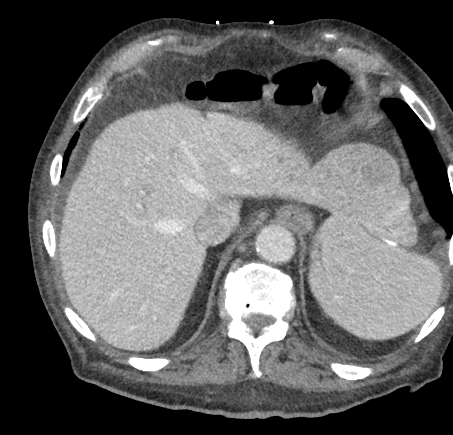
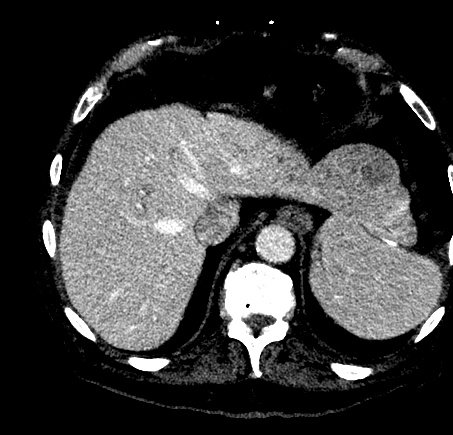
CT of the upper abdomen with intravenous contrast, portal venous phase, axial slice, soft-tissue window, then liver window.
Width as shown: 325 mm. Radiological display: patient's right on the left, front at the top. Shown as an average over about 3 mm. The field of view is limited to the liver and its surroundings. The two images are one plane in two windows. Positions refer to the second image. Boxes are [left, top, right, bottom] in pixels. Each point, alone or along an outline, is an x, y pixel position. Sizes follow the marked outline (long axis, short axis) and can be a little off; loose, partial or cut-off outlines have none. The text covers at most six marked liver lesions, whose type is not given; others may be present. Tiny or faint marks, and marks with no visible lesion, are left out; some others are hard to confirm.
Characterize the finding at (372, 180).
Large faintly hypoattenuating mass lesion mainly in the left lobe. It is hypoattenuating to the liver parenchyma by about 10 HU (100 versus 110 HU).
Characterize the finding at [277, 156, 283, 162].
Hypoattenuating lesion in the left hepatic lobe, about 5 mm. At this size it is too small to characterize.